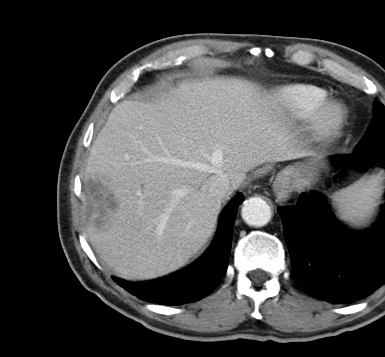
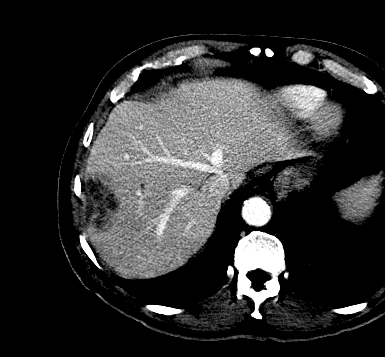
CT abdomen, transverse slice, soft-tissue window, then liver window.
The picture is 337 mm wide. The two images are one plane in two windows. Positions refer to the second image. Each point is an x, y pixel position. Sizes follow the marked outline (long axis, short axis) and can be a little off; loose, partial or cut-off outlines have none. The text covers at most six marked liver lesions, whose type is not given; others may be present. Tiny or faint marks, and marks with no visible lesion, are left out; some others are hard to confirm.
This slice shows a hypoattenuating mass in the right hepatic lobe. This slice passes near its upper end. It measures about 50 HU against about 100 HU in the liver around it. It lies at (101, 205).